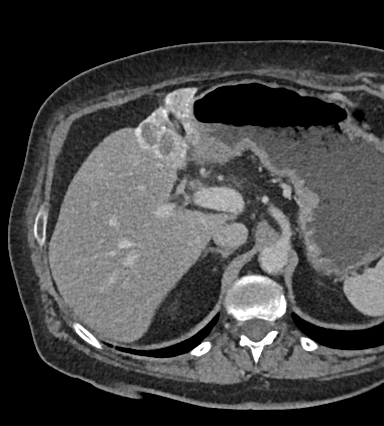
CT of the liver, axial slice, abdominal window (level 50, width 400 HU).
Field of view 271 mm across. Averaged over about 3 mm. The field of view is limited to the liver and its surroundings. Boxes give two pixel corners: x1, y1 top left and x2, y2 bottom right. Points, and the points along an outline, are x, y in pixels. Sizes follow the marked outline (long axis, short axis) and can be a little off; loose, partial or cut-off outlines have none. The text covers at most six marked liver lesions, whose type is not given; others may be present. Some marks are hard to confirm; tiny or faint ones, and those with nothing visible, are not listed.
Ovoid heterogeneous lesion in the liver, about 27 x 16 mm. It is heterogeneous, ranging from about 35 to 120 HU. Its outline runs through 146,123 152,123 164,131 172,134 174,142 173,147 169,153 163,154 155,145 151,145 146,142 141,134 142,127.